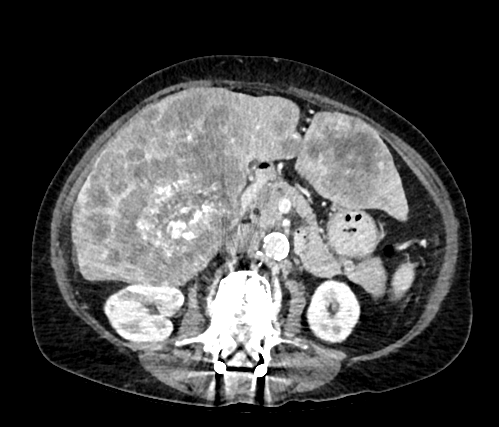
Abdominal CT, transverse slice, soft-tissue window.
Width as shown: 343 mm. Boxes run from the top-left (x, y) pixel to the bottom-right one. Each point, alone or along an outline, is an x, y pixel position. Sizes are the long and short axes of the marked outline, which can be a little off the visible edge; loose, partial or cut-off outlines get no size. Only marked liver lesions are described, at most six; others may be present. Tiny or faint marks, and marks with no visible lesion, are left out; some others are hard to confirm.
Description: One marked liver lesion appears as three separate parts on this slice. (1a) Heterogeneous part, 14.1 x 10.2 cm, in the liver, within (87, 88) to (243, 285). (1b) Hypoattenuating part, 6.7 x 5.3 cm, in the left lobe, outline 327,126 338,130 362,129 376,136 387,156 385,166 388,178 379,192 383,203 372,200 362,205 354,205 323,190 321,183 327,171 326,167 320,158 310,158 305,152 305,146 310,140 319,138. (1c) Hypoattenuating part, 3.4 x 1.5 cm overall, in the left liver lobe, outline 288,106 292,107 294,110 293,124 289,134 301,145 301,148 296,153 291,155 286,155 282,152 280,144 283,137 276,133 273,127 276,117 285,107. Part 1a is heterogeneous, ranging from about 60 to 170 HU.